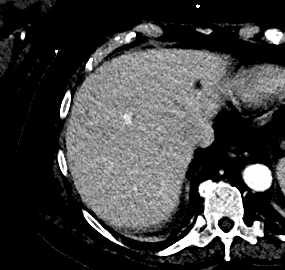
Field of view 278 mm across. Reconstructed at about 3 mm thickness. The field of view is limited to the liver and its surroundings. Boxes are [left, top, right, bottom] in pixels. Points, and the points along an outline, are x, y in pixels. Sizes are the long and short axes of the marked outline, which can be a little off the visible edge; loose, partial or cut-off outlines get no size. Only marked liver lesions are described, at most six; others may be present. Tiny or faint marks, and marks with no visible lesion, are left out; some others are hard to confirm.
CT of the liver, transverse slice, liver window.
FINDINGS: There is a hypoattenuating lesion in the left lobe, measuring about 10 x 8 mm. It is hypoattenuating to the liver parenchyma by about 75 HU (35 versus 110 HU). It is well circumscribed. Position: [194, 80, 201, 89].
IMPRESSION: Hypoattenuating lesion in the left lobe, 1.0 cm on this slice.